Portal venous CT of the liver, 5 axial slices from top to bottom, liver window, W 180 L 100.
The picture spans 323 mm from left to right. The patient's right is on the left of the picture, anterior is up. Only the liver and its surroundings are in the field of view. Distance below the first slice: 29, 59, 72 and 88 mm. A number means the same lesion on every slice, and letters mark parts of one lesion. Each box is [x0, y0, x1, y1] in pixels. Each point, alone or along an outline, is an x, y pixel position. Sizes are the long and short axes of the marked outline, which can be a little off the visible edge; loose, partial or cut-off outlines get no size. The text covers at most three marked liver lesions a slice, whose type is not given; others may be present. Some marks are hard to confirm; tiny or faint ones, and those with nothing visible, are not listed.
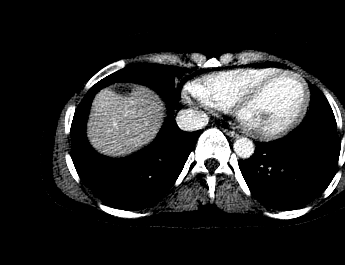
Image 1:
(1) Oval poorly enhancing, hypoattenuating lesion in the right hepatic lobe, toward the front, about 18 x 13 mm. It measures about 40 HU against about 120 HU in the liver around it. Location on the image: [114, 82, 132, 95].
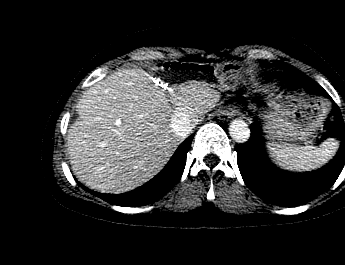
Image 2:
(2) There is a poorly enhancing, hypoattenuating focal lesion in the right hepatic lobe. It measures about 55 HU against about 130 HU in the liver around it. Its margin is well defined. Location on the image: (74, 115).
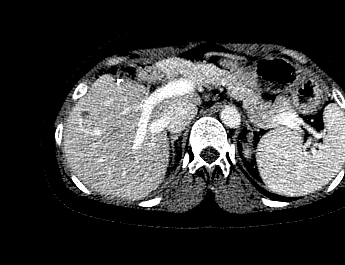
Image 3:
(3) This slice shows a hypoattenuating lesion in the right liver lobe, about 8 mm. It is too small to characterize. Location on the image: [81, 111, 88, 117].
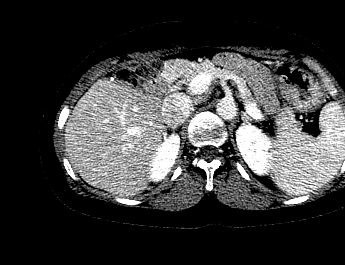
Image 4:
No liver lesion is outlined on this slice.
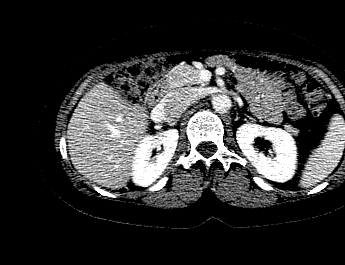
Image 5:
No focal liver lesion is marked on this slice.
IMPRESSION: Three liver lesions are marked in the scan in the right lobe. The largest has a longest axial diameter of 18 mm over all slices, spans 13 mm from top to bottom and holds about 1.9 mL.